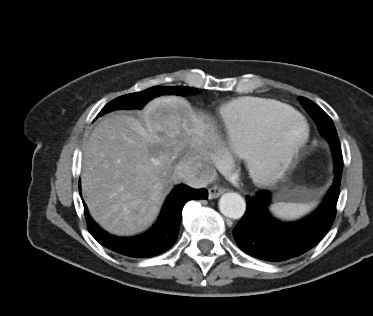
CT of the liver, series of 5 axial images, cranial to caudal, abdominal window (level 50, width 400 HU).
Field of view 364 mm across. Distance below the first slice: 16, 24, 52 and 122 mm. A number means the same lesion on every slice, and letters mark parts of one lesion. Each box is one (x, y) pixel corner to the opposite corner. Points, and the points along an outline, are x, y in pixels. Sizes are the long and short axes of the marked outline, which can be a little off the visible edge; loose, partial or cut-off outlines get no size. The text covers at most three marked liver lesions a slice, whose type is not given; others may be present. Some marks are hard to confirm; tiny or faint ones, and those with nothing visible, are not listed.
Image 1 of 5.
(1) Large heterogeneous lesion in the liver. It is heterogeneous, ranging from about 45 to 105 HU. It could be a cluster of lesions or two adjacent lesions that have merged. It lies at (174, 124).
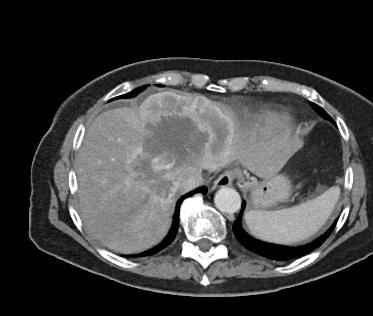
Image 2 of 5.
(1) There is a large hypoattenuating mass in the liver. Its attenuation is about 60 HU; the adjacent liver is about 85 HU. It is heterogeneous, ranging from about 25 to 115 HU. It lies at (181, 133).
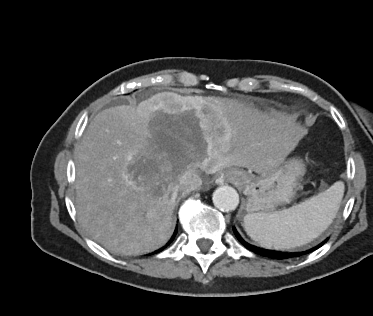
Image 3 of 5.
(1) This slice shows a large lobulated heterogeneous mass in the liver. Its attenuation is heterogeneous, from about 20 to 120 HU. It may consist of adjoining lesions. It lies at (183, 132).
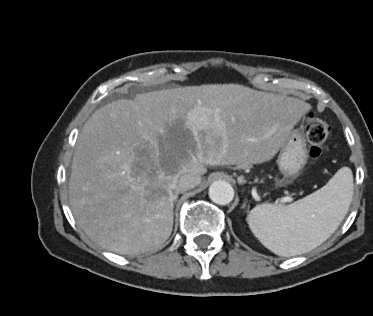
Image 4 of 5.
(1) Heterogeneous mass lesion in the liver, about 10.7 x 6.2 cm overall. It is heterogeneous, ranging from about 30 to 115 HU. It may consist of adjoining lesions. Outline: 195,108 205,108 213,115 223,141 222,155 213,161 205,160 199,154 194,156 189,164 170,178 165,199 148,201 144,184 130,173 133,149 142,141 154,143 165,124 177,118 186,121.
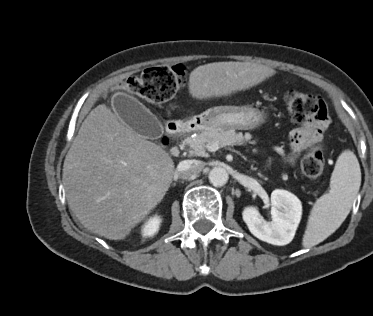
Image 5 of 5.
No marked lesion here.
IMPRESSION: One marked liver lesion is seen on these slices in both lobes.